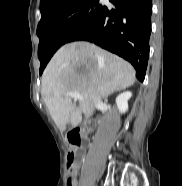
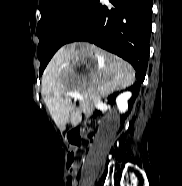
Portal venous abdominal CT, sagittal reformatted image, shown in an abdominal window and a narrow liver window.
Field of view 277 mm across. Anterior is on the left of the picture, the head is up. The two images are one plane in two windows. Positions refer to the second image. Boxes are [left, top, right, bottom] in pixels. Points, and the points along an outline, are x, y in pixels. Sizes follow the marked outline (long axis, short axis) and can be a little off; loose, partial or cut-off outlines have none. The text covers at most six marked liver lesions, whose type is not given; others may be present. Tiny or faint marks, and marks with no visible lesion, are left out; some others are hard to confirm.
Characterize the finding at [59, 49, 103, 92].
Hypoattenuating mass in the liver, about 72 x 59 mm. It measures about 85 HU against about 110 HU in the liver around it.
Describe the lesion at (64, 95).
Hypoattenuating focal lesion in the liver.